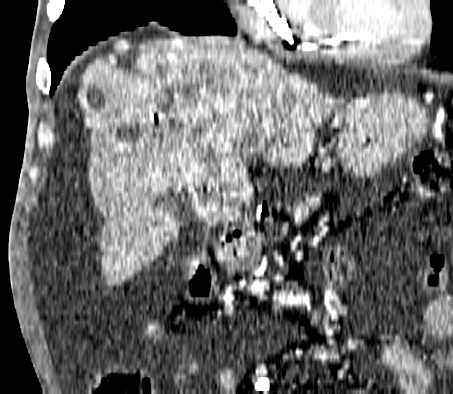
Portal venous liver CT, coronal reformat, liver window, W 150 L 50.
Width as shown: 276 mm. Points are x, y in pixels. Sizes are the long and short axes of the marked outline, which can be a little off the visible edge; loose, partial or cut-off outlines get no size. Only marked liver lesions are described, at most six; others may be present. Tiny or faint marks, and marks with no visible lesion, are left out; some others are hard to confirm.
On this image: This plane shows at least three marked liver lesions. (1) Large lesion, in the liver, at (250, 95). (2) 10 by 7 mm hyperattenuating lesion in the liver, subcapsular, at (175, 41). (3) Hypoattenuating, poorly enhancing focal lesion in the liver, at (164, 198).
Summary: Multiple liver lesions in both lobes.